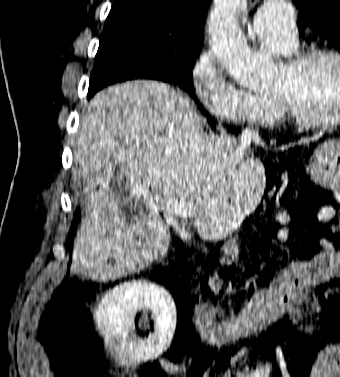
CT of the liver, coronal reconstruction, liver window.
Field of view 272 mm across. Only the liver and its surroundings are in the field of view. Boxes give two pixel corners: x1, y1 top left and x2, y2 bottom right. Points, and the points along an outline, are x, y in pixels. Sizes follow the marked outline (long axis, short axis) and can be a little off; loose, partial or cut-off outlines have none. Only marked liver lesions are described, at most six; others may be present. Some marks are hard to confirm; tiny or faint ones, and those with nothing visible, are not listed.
At least two marked liver lesions are seen on this plane. (1) Hypoattenuating lesion, in the right hepatic lobe, at (132, 208). This plane passes near its edge. (2) Hypoattenuating lesion, 0.8 cm, in the right hepatic lobe, within x1=107 y1=257 x2=115 y2=264. At this size, lesion 2 is too small to characterize. Lesion 1's attenuation is about 25 HU; the adjacent liver is about 65 HU. It may consist of adjoining lesions.